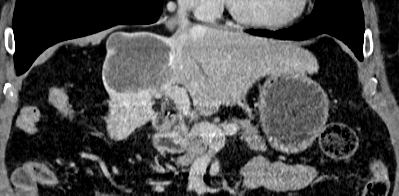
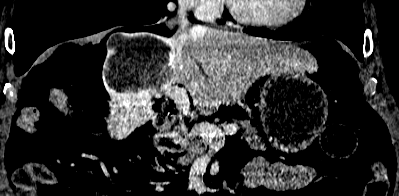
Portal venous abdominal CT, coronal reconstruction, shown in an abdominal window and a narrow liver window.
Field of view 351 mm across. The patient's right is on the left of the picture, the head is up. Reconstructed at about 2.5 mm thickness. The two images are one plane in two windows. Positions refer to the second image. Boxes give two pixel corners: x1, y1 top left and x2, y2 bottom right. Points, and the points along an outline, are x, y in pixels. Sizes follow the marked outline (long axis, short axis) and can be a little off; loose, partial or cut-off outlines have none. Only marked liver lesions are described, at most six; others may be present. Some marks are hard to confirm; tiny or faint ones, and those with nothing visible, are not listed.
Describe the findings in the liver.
Round hypoattenuating lesion in the liver, subcapsular, about 6.5 x 6.4 cm.
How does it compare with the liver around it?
Its attenuation is about 45 HU; the adjacent liver is about 125 HU. It enhances only in part, measuring from about 20 to 90 HU.
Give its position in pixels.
Position: x1=104 y1=34 x2=170 y2=95.